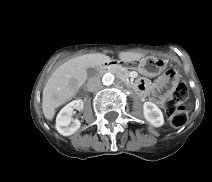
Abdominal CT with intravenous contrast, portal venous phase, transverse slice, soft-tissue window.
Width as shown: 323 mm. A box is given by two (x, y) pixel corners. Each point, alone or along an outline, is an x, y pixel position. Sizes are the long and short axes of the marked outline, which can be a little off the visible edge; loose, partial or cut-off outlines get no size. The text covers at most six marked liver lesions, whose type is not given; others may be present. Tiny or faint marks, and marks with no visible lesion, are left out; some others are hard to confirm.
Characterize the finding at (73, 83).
Round hypoattenuating lesion in the right liver lobe, about 2.1 x 1.7 cm. It measures about 85 HU against about 115 HU in the liver around it.
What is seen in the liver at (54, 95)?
Round hypoattenuating lesion in the right hepatic lobe, about 1.4 x 1.2 cm. It is hypoattenuating to the liver parenchyma by about 20 HU (95 versus 115 HU).